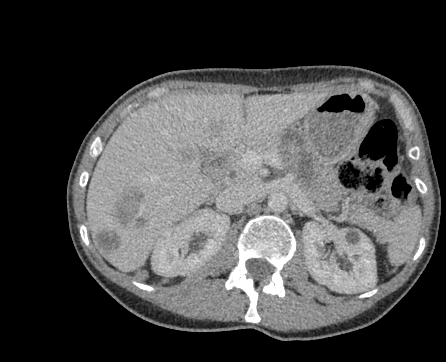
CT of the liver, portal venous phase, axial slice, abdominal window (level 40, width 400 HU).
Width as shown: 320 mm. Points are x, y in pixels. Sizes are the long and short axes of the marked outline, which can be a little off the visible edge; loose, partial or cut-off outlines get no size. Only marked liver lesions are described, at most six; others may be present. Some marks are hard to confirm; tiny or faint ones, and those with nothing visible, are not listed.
This slice shows four marked areas, which belong to two liver lesions. (1a) 3.0 x 2.3 cm oval hypoattenuating part in the right hepatic lobe, at (127, 209). (1b) 1.9 x 1.7 cm hypoattenuating, poorly enhancing part in the right liver lobe, toward the back, at (108, 242). (2a) Hypoattenuating part, 1.4 x 1.3 cm, in the liver, at (215, 128). (2b) Round hypoattenuating part, 1.2 x 1.1 cm, in the liver, at (188, 154). Part 1a measures about 60 HU against about 100 HU in the liver around it.